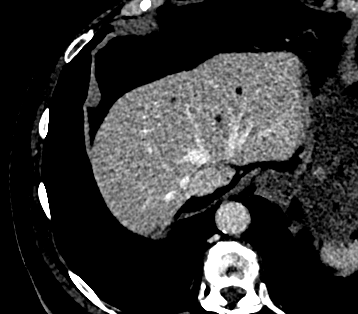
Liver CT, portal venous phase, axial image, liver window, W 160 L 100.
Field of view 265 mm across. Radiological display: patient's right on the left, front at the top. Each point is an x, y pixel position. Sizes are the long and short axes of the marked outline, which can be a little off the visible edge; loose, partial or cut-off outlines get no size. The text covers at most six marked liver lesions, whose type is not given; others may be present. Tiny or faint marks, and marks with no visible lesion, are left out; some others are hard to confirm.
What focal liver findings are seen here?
Three focal liver lesions are marked on this slice. (1) 0.6 cm hypoattenuating lesion in the left liver lobe, at (238, 90). (2) 0.5 cm hypoattenuating focal lesion in the left hepatic lobe, at (218, 118). (3) Hypoattenuating lesion, 0.4 cm, in the liver, at (173, 99). At this size, all are too small to characterize.